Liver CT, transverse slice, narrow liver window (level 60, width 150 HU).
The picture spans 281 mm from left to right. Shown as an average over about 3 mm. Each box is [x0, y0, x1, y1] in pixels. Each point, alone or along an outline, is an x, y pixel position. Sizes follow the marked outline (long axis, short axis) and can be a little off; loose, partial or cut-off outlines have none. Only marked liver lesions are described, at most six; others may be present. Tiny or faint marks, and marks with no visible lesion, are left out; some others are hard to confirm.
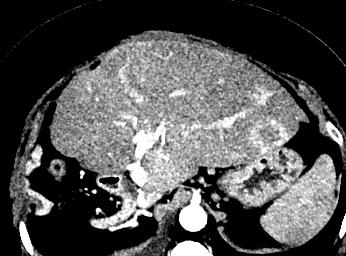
This slice shows a mildly hypoattenuating focal lesion in the liver. It is hypoattenuating to the liver parenchyma by about 10 HU (70 versus 80 HU). Location on the image: (269, 134).